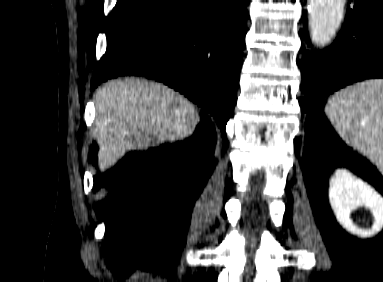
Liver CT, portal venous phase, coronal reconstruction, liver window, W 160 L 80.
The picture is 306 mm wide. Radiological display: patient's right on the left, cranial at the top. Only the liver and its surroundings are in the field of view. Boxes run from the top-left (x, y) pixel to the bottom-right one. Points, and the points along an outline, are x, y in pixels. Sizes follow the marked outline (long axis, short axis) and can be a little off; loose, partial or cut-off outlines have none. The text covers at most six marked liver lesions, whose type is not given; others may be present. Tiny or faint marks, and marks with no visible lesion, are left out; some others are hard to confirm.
FINDINGS: This plane shows a hypoattenuating lesion in the right liver lobe. It is hypoattenuating to the liver parenchyma by about 20 HU (70 versus 90 HU). Position: (147, 137).
Impression: Hypoattenuating lesion in the right liver lobe.